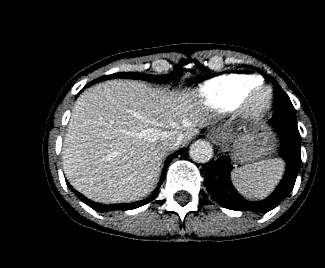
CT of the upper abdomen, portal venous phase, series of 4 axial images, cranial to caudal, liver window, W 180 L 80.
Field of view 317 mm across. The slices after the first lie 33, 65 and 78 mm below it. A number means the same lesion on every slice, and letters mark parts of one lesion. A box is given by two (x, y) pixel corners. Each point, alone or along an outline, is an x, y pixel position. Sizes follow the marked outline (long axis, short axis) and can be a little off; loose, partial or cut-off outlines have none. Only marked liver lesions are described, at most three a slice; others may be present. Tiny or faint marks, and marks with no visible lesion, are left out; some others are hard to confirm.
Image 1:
No liver lesion is outlined on this slice. The liver measures about 110 HU.
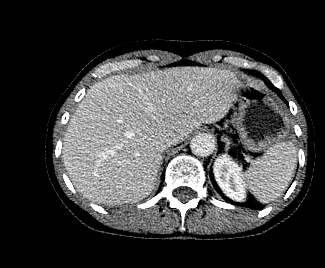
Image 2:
No focal liver lesion is marked on this slice. Liver attenuation is about 110 HU.
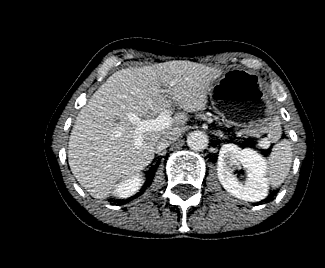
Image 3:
(1) There is a hypoattenuating lesion in the right liver lobe, measuring about 0.5 cm. It is too small to characterize. It lies within (115, 118)-(119, 122).
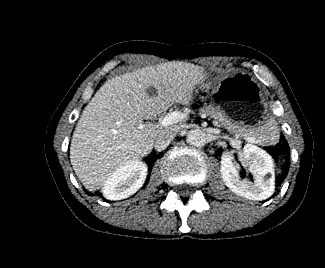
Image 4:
(2) There is a poorly enhancing, hypoattenuating lesion in the liver, measuring about 1.3 x 1.1 cm. Its attenuation is about 55 HU; the adjacent liver is about 100 HU. Its bounding box is (146, 86)-(157, 96).
Summary: Two liver lesions are marked in the scan. The largest spans 12 mm transverse, 11 mm anteroposterior and 13 mm craniocaudal, volume about 1 mL.